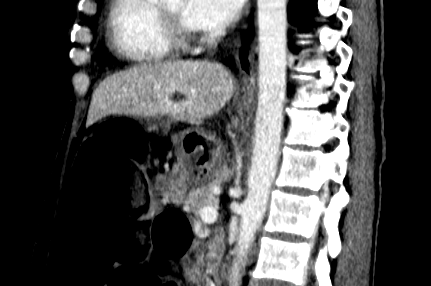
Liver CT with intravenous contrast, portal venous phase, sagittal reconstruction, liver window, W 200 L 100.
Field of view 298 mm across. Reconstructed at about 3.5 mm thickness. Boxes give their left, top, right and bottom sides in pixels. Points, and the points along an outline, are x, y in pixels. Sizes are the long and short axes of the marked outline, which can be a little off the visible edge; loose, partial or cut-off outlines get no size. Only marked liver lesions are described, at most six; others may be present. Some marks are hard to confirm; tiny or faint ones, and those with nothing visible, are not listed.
There is a poorly enhancing, hypoattenuating lesion in the left hepatic lobe, measuring about 1.1 x 0.8 cm. It is hypoattenuating to the liver parenchyma by about 75 HU (55 versus 130 HU). It is well circumscribed. Position: left=170, top=91, right=185, bottom=102.